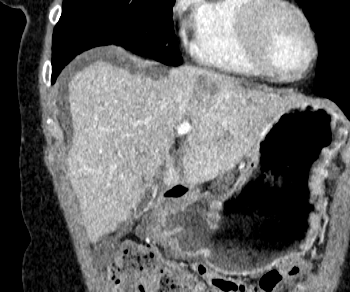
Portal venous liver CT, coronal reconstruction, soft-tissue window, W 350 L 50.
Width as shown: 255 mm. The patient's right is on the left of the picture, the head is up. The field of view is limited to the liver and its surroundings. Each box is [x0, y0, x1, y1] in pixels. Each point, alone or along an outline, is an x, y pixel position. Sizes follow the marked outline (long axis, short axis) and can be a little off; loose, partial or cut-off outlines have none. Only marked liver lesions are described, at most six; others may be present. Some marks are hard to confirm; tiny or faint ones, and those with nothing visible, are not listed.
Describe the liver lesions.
Hypoattenuating focal lesion in the left lobe, about 2.4 x 1.8 cm.
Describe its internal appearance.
Its attenuation is about 80 HU; the adjacent liver is about 125 HU. It enhances unevenly, from about 55 to 120 HU.
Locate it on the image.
Location on the image: [192, 74, 219, 105].